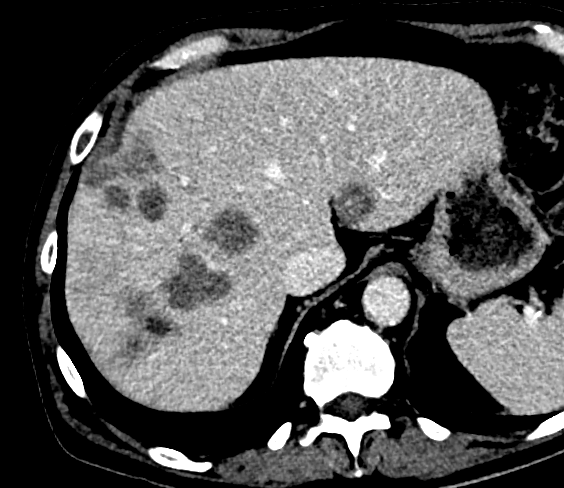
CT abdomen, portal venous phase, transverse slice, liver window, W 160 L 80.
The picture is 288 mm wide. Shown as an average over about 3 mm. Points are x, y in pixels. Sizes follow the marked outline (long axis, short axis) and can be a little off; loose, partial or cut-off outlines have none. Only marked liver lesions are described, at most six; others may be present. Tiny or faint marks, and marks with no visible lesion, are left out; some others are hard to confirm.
Description: There are six marked areas on this slice; they are parts of three liver lesions. (1a) Lobulated hypoattenuating part, in the right hepatic lobe, anteriorly, at (137, 160). It is larger on the slices below. (2a) 35 x 29 mm poorly enhancing, hypoattenuating part in the right liver lobe, at (193, 283). (2b) Hypoattenuating part, 36 x 22 mm overall, in the right hepatic lobe, posteriorly, at (150, 326). (2c) 28 x 24 mm poorly enhancing, hypoattenuating part in the liver, at (232, 231). (3) 23 x 23 mm hypoattenuating lesion mainly in the left lobe, abutting the liver capsule, at (354, 203). (1b) Poorly enhancing, hypoattenuating part in the right liver lobe, at (151, 202). It is larger on the slices below. Part 1a is hypoattenuating to the liver parenchyma by about 35 HU (70 versus 105 HU). It may consist of adjoining lesions.
IMPRESSION: Multiple liver lesions in both lobes. All are hypoattenuating to the liver.